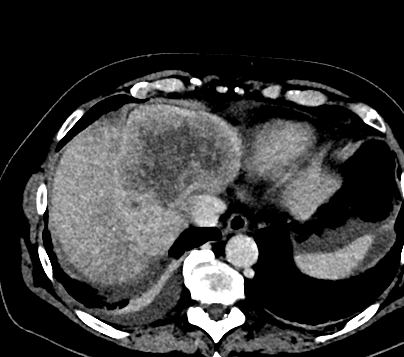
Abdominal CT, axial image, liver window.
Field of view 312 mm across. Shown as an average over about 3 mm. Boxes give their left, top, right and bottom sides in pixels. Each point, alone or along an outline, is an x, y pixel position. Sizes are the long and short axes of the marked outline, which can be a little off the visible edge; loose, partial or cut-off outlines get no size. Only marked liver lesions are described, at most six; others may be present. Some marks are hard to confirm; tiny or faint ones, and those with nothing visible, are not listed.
FINDINGS: This slice shows two marked areas that join into one lesion outside it. (1a) Large hypoattenuating part, in the liver, at (168, 155). (1b) 7 mm hypoattenuating part in the right lobe, outline (132, 200) (138, 203) (137, 207) (132, 207) (130, 205) (130, 202). Part 1a's attenuation is about 50 HU; the adjacent liver is about 85 HU.